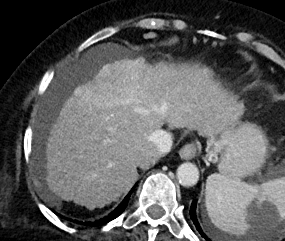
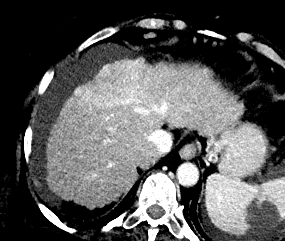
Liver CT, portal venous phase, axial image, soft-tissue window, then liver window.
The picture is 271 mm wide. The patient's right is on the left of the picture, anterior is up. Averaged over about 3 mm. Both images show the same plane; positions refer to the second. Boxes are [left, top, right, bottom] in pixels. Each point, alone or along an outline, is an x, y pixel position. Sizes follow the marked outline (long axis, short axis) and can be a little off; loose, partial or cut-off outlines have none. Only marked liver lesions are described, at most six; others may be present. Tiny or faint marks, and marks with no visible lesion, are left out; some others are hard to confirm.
- Findings: This slice shows a large slightly hyperattenuating lesion in the liver.
- Appearance: Its attenuation is about 95 HU; the adjacent liver is about 85 HU.
- Position: (115, 84).
- Impression: Large slightly hyperattenuating lesion in the liver.